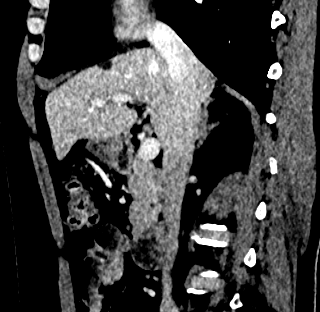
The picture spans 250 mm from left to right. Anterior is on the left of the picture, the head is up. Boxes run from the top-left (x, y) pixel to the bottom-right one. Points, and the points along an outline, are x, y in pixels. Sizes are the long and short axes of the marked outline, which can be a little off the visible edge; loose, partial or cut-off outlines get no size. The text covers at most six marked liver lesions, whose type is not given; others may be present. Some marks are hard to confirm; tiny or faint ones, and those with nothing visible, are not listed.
Portal venous liver CT, sagittal reconstruction, liver window.
- Findings: Rounded hypoattenuating lesion in the liver, about 1.0 x 0.9 cm.
- Appearance: Its attenuation is about 10 HU; the adjacent liver is about 105 HU. Its margin is well defined.
- Position: Its edge follows 103,58 106,58 110,61 111,66 109,69 104,69 99,66 100,60.
- Impression: Rounded hypoattenuating lesion in the liver, 1.0 cm on this plane.